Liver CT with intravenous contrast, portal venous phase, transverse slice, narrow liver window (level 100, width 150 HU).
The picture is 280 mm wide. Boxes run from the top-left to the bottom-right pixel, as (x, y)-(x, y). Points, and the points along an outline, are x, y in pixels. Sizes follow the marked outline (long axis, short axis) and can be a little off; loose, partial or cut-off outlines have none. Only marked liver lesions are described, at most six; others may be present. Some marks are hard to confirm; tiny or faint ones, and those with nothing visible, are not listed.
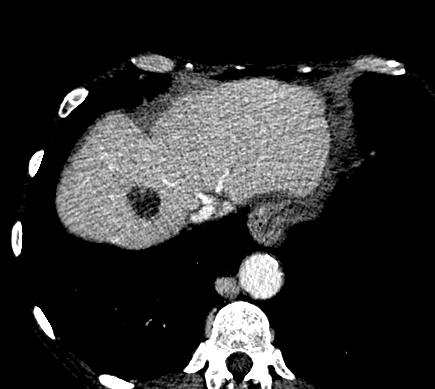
Description: Round hypoattenuating, poorly enhancing focal lesion in the liver, about 23 x 20 mm. It is hypoattenuating to the liver parenchyma by about 65 HU (50 versus 115 HU). It is well defined. Location on the image: (127, 186)-(159, 218).
Impression: Round hypoattenuating, poorly enhancing focal lesion in the liver, up to 2.3 cm here.